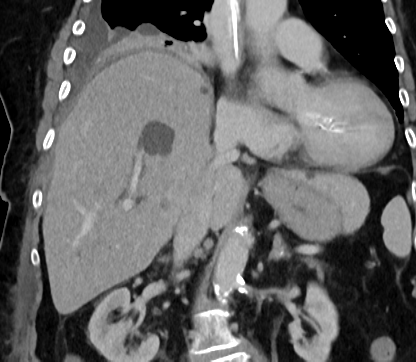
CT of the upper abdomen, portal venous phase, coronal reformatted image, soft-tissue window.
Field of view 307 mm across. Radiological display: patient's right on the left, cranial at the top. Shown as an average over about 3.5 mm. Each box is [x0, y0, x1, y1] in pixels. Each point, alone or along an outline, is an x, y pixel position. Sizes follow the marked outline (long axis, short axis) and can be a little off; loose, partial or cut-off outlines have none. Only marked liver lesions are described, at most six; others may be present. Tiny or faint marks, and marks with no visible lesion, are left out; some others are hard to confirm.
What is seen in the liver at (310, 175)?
Hypoattenuating lesion in the left hepatic lobe. Only its margin lies in this plane.
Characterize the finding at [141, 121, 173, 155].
Round hypoattenuating lesion in the liver, about 2.8 x 2.5 cm. It measures about 10 HU against about 85 HU in the liver around it. It is well defined.
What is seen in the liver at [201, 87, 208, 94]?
Hypoattenuating lesion in the liver, about 0.6 cm. It is too small to characterize.